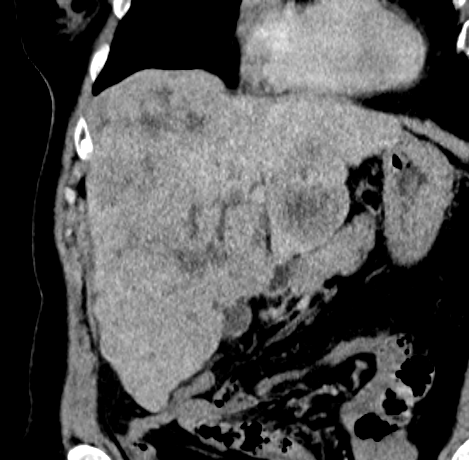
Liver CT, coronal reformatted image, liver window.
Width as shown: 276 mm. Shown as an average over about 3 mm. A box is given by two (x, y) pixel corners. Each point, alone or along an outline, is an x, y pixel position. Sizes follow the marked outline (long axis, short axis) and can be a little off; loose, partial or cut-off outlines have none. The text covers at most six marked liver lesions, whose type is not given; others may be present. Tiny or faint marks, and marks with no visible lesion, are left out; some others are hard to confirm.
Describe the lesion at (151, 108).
Large slightly hypoattenuating mass mainly in the right lobe. It is hypoattenuating to the liver parenchyma by about 10 HU (60 versus 70 HU).
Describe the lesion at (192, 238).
Large heterogeneous mass lesion mainly in the right lobe. It could be a cluster of lesions or two adjacent lesions that have merged.
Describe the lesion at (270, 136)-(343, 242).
Hypoattenuating lesion mainly in the left lobe, about 6.4 x 4.3 cm. Its attenuation is about 55 HU; the adjacent liver is about 75 HU. It is heterogeneous, ranging from about 25 to 80 HU.